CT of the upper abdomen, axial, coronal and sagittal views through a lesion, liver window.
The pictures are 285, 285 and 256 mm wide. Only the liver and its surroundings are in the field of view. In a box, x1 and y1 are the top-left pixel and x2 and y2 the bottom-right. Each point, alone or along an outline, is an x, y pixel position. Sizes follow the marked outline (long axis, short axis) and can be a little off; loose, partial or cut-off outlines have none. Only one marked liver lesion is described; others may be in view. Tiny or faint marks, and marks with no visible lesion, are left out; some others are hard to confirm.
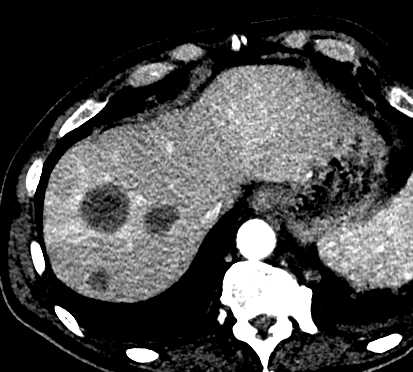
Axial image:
There is a hypoattenuating lesion in the right lobe, measuring about 35 by 33 mm. It measures about 40 HU against about 120 HU in the liver around it. It is well defined. Position: x1=80 y1=184 x2=129 y2=232.
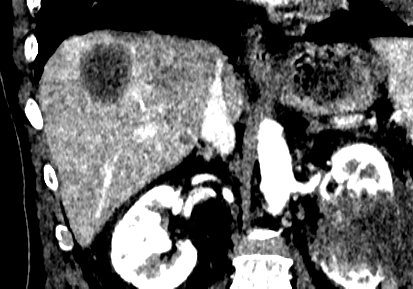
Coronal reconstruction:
42 by 35 mm. Its bounding box is x1=81 y1=44 x2=130 y2=103.
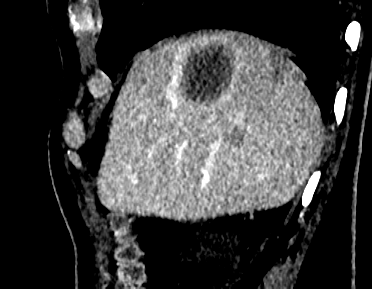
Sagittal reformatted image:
45 by 34 mm. Position: x1=183 y1=44 x2=232 y2=103.
IMPRESSION: The lesion has a longest axial diameter of 35 mm over all slices, spans 43 mm from top to bottom and holds about 27 mL.